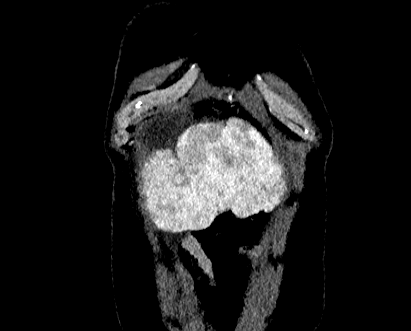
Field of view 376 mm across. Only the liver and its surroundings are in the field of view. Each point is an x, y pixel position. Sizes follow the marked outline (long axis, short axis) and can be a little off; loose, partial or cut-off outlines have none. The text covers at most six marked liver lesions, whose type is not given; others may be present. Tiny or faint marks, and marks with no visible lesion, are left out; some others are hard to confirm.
Portal venous liver CT, coronal reformatted image, liver window.
FINDINGS: This plane shows at least two marked liver lesions. (1) Large mass lesion with heterogeneous contrast enhancement, in the left lobe, at (201, 141). (2) Hypoattenuating lesion, in the left hepatic lobe, at (220, 193). Lesion 1's outline is notched, as when neighboring lesions touch.
IMPRESSION: Multiple liver lesions in the left lobe.